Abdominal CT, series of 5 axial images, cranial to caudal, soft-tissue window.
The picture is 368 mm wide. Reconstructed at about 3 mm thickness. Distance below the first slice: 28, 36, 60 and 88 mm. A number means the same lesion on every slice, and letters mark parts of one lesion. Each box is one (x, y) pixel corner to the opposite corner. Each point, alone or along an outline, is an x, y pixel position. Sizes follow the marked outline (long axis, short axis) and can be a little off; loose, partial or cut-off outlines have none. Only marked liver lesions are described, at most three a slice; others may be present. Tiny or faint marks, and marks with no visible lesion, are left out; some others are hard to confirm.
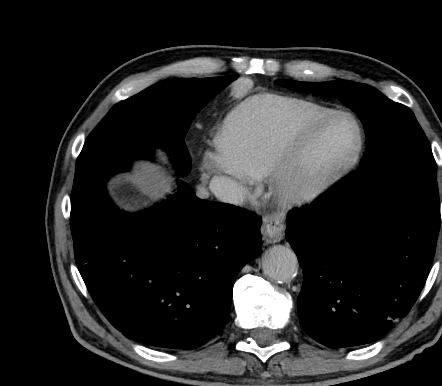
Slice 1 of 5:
(1) A hypoattenuating lesion is seen in the right hepatic lobe, subcapsular. This slice passes near its upper end. It is hypoattenuating to the liver parenchyma by about 50 HU (35 versus 85 HU). Location on the image: (151, 180).
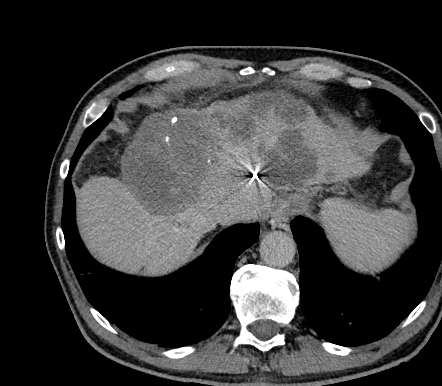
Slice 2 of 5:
This slice shows two marked liver lesions. (1) Large hypoattenuating mass in the liver, at (163, 167). (2) Hypoattenuating lesion, 6 mm, in the left lobe, within (326, 172) to (332, 178). Lesion 2 is too small to characterize. Lesion 1 is hypoattenuating to the liver parenchyma by about 45 HU (35 versus 80 HU). It could be a cluster of lesions or two adjacent lesions that have merged.
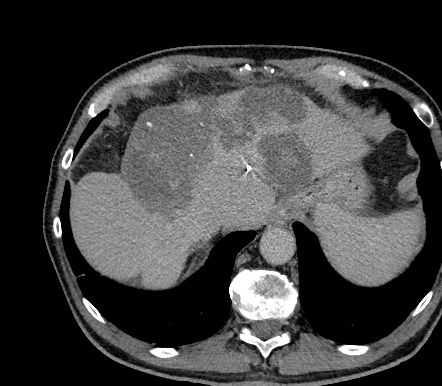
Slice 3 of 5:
This slice shows two marked areas that join into one lesion outside it. (1a) Hypoattenuating part in the liver, 164 x 82 mm overall, within (123, 78) to (306, 214). (1b) 55 x 46 mm rounded hypoattenuating part in the left liver lobe, within (258, 131) to (313, 190). Part 1a is hypoattenuating to the liver parenchyma by about 40 HU (40 versus 80 HU). It may consist of adjoining lesions.
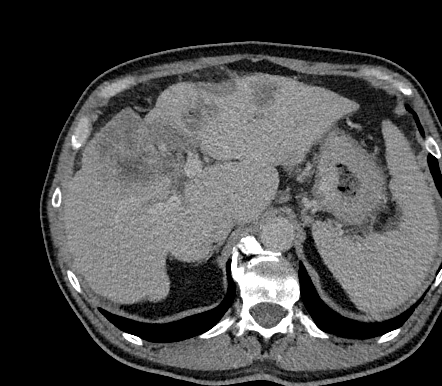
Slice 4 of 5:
This slice shows at least two marked areas that join into one lesion outside it. (1a) Large hypoattenuating part, in the liver, at (128, 152). (1b) 25 x 23 mm rounded hypoattenuating part in the left hepatic lobe, within (251, 80) to (278, 107). Part 1a is hypoattenuating to the liver parenchyma by about 35 HU (45 versus 80 HU). It could be a cluster of lesions or two adjacent lesions that have merged.
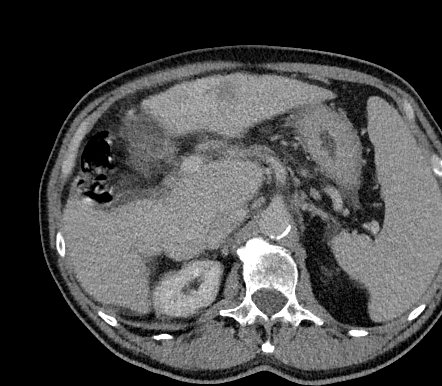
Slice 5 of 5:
(1) There is a round hypoattenuating focal lesion in the left hepatic lobe. This slice passes near its lower end. It measures about 60 HU against about 90 HU in the liver around it. Location on the image: (225, 90).
Conclusion: Two liver lesions are marked in the scan in both lobes.